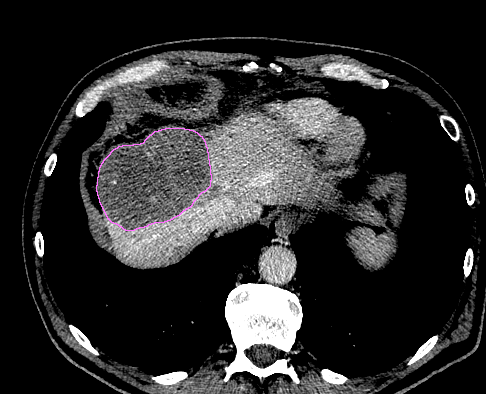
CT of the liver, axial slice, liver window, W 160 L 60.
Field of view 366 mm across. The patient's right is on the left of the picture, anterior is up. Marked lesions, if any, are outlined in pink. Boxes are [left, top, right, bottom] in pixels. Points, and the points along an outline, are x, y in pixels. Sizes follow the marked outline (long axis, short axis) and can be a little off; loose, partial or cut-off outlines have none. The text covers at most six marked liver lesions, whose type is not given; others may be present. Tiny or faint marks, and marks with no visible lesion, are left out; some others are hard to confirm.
On this image: This slice shows an oval hypoattenuating mass mostly in the right hepatic lobe, subcapsular, about 93 x 68 mm. It measures about 40 HU against about 85 HU in the liver around it.
Impression: Oval hypoattenuating mass mostly in the right hepatic lobe, 9.3 cm on this slice.